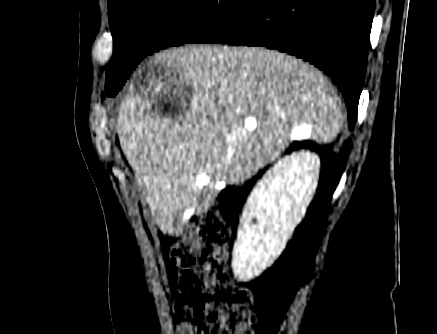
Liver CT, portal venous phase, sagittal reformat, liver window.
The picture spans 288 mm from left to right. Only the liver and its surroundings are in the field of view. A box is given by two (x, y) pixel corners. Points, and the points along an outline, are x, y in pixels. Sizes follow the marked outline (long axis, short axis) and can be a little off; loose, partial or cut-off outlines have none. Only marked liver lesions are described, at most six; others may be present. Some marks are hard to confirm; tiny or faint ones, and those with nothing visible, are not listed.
FINDINGS: This plane shows three marked liver lesions. (1) 43 x 34 mm hypoattenuating mass in the right liver lobe, outline (149, 61) (168, 61) (169, 64) (173, 64) (174, 67) (180, 70) (183, 78) (191, 88) (188, 111) (182, 114) (181, 117) (177, 117) (176, 120) (169, 120) (168, 117) (158, 117) (152, 111) (149, 103) (134, 93) (132, 87) (133, 76) (139, 73). (2) 13 x 11 mm markedly hyperattenuating lesion in the right liver lobe, abutting the liver capsule, outline (303, 124) (304, 127) (309, 127) (309, 139) (293, 139) (292, 134) (295, 127) (302, 127). (3) Markedly hyperattenuating lesion, 8 mm, in the right hepatic lobe, outline (198, 176) (207, 176) (207, 184) (198, 184). Lesion 3 is too small to characterize. Lesion 1 is hypoattenuating to the liver parenchyma by about 35 HU (65 versus 100 HU).
Impression: Multiple liver lesions in the right lobe, up to 4.3 cm here.